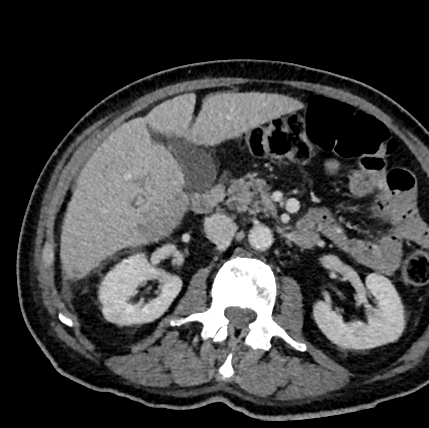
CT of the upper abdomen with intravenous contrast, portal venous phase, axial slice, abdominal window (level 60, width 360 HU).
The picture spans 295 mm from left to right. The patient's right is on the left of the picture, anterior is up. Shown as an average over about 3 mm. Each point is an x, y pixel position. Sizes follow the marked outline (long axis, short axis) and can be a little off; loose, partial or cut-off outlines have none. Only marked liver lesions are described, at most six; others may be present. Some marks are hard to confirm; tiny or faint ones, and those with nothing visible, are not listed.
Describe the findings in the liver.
A hypoattenuating mass is seen in the right liver lobe, subcapsular. This slice passes near its lower end.
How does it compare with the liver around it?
Its attenuation is about 70 HU; the adjacent liver is about 90 HU.
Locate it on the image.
Location on the image: (158, 222).